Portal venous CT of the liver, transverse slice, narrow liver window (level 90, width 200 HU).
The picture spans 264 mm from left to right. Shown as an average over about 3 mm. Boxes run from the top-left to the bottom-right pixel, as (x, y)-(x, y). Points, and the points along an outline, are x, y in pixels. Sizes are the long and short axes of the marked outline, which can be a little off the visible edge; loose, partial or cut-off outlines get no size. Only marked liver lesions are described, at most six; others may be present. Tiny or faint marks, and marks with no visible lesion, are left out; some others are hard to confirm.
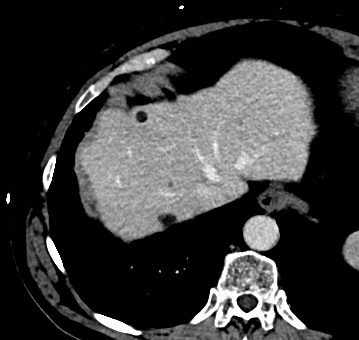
FINDINGS: Two marked liver lesions are seen on this slice. (1) Hypoattenuating lesion, 13 by 11 mm, in the right hepatic lobe, subcapsular, within (159, 214)-(175, 227). (2) Hypoattenuating focal lesion, 9 mm, in the liver, within (136, 111)-(146, 122). Lesion 2 is too small to characterize. Lesion 1 is hypoattenuating to the liver parenchyma by about 105 HU (5 versus 110 HU). Its margin is well defined.
Summary: Multiple liver lesions, up to 1.3 cm here.